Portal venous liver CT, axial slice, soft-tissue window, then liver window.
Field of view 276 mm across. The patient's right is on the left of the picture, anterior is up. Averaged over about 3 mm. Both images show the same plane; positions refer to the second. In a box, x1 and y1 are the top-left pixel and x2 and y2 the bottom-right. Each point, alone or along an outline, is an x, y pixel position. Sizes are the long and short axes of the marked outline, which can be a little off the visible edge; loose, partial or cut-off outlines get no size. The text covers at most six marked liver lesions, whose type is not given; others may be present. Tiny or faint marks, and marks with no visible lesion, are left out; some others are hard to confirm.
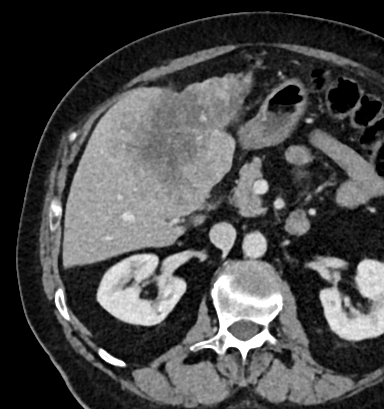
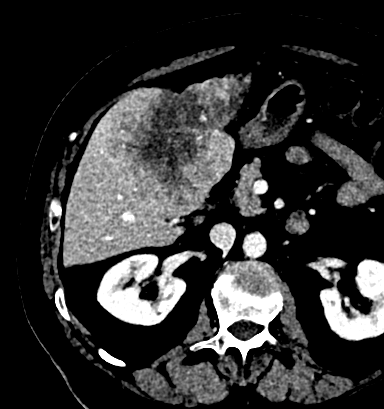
Large lobulated hypoattenuating mass lesion in the liver. It is hypoattenuating to the liver parenchyma by about 40 HU (60 versus 100 HU). It enhances only in part, measuring from about 25 to 95 HU. Its outline is notched, as when neighboring lesions touch. Position: (166, 144).